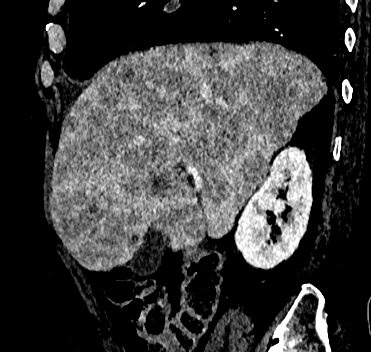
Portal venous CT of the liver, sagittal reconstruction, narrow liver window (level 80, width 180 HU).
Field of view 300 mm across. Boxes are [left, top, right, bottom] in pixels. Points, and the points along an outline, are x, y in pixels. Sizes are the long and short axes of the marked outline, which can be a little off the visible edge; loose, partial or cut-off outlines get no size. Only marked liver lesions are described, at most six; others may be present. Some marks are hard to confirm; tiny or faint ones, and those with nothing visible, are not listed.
- Findings: This plane shows at least seven marked areas that join into one lesion outside it. (1a) Large hypoattenuating part, in the right lobe, at (272, 87). (1b) Large slightly hypoattenuating part, in the liver, at (107, 133). (1c) Large lobulated hypoattenuating part in the liver, at (98, 240). (1d) Large hypoattenuating part, in the right lobe, at (191, 220). (1e) Lobulated poorly enhancing, hypoattenuating part, 38 x 24 mm overall, in the liver, within [125, 169, 171, 197]. (1f) Round hypoattenuating part, 25 x 22 mm, in the right liver lobe, toward the back, within [240, 156, 266, 185].
- Appearance: Part 1a's attenuation is about 70 HU; the adjacent liver is about 95 HU. It could be a cluster of lesions or two adjacent lesions that have merged.